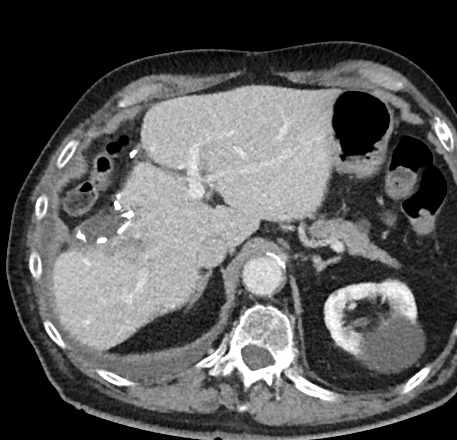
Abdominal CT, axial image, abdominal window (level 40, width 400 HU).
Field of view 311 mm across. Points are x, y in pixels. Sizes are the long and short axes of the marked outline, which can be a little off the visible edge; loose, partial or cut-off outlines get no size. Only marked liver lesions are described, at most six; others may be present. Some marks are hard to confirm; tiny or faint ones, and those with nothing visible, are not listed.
Findings: A hypoattenuating lesion is seen in the right hepatic lobe. This slice passes near its lower end. Its attenuation is about 95 HU; the adjacent liver is about 125 HU. It is heterogeneous, ranging from about 60 to 120 HU. Its outline is notched, as when neighboring lesions touch. Position: (133, 247).
IMPRESSION: Hypoattenuating lesion in the right hepatic lobe on this slice.